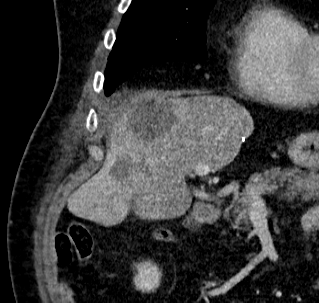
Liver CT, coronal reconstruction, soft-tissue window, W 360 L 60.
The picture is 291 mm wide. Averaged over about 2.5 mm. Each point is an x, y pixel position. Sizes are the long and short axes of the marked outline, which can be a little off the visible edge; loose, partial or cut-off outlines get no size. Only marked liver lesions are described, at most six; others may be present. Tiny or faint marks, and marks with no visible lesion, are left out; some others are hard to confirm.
Findings: One marked liver lesion appears as two separate parts on this plane. (1a) Rounded hypoattenuating part, 48 x 41 mm, in the liver, at (149, 118). (1b) Hypoattenuating part, in the right liver lobe, at (124, 167). Part 1a measures about 20 HU against about 70 HU in the liver around it.